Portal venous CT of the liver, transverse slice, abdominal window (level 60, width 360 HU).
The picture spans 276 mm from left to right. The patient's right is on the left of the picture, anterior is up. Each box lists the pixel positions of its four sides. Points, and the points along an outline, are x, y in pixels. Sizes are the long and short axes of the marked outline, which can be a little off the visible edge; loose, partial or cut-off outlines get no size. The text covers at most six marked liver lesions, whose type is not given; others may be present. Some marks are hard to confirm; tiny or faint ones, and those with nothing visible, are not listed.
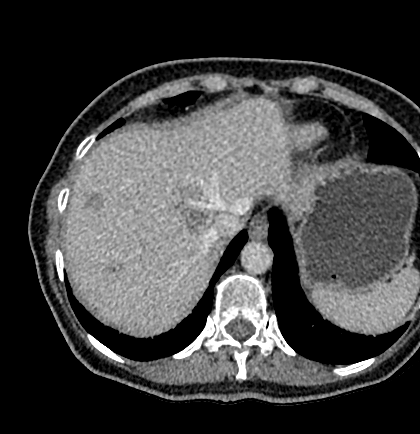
- Findings: This slice shows three marked liver lesions. (1) Poorly enhancing, hypoattenuating lesion in the liver, at (195, 219). This slice passes near its upper end. (2) 10 x 9 mm round hypoattenuating lesion in the right lobe, outline (94, 195) (98, 196) (100, 199) (100, 206) (96, 209) (87, 206) (89, 197). (3) Hypoattenuating lesion, in the right hepatic lobe, at (114, 268). This slice passes near its upper end.
- Appearance: Lesion 1 measures about 55 HU against about 105 HU in the liver around it.
- Impression: Three liver lesions on this slice. All are hypoattenuating to the liver.